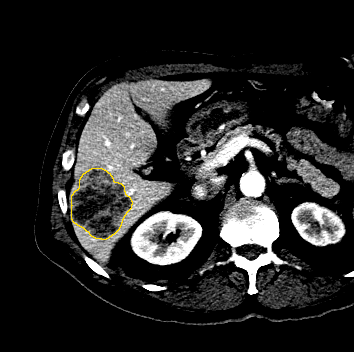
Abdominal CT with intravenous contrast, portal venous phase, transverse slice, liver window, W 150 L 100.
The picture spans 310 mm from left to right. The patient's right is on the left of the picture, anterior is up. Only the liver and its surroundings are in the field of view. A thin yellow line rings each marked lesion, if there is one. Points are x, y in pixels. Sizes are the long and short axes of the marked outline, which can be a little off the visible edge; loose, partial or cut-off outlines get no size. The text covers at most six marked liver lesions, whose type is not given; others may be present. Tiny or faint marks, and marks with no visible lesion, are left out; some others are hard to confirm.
{"findings": "This slice shows a rounded hypoattenuating mass in the right liver lobe, about 62 by 53 mm.", "appearance": "It is hypoattenuating to the liver parenchyma by about 70 HU (55 versus 125 HU). It enhances only in part, measuring from about 25 to 90 HU.", "impression": "Rounded hypoattenuating mass in the right liver lobe, 6.2 cm on this slice."}